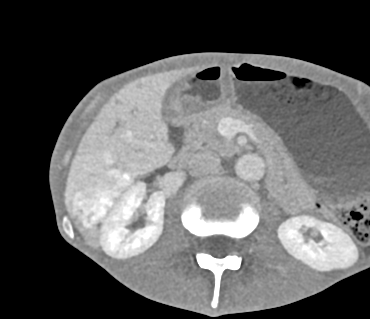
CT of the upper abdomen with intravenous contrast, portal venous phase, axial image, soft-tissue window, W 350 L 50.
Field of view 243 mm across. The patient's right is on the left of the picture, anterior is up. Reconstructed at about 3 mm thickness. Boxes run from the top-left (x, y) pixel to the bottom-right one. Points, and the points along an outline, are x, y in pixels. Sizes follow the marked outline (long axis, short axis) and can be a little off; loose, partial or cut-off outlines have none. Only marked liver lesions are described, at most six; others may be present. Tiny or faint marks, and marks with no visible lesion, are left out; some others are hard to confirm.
Description: This slice shows a hyperattenuating mass lesion in the right liver lobe, about 48 by 25 mm. Its attenuation is about 170 HU; the adjacent liver is about 140 HU. It enhances unevenly, from about 140 to 210 HU. Its edge follows 110,167 117,167 121,170 129,171 132,176 131,182 116,197 99,222 94,227 88,228 84,226 80,220 73,216 70,210 72,197 86,183.
Summary: Hyperattenuating mass lesion in the right liver lobe, up to 4.8 cm here.